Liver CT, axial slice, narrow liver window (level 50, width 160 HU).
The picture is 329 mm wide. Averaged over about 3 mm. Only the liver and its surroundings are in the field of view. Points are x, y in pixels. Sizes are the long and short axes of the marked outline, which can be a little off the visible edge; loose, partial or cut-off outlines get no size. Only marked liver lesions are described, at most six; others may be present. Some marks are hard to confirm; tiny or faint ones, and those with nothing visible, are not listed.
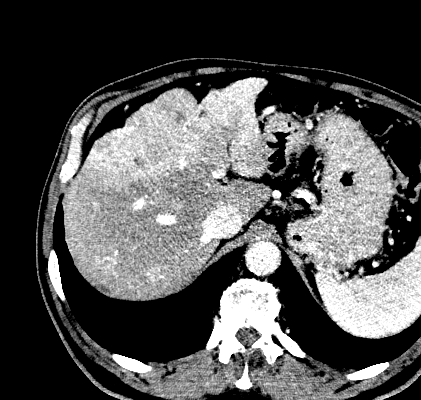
On this image: This slice shows at least three marked liver lesions. (1) Lesion, in the left lobe, at (210, 140). (2) Lesion in the right liver lobe, anteriorly, subcapsular, at (101, 144). (3) 5 mm hypoattenuating lesion in the left hepatic lobe, at (202, 113). At this size, lesion 3 is too small to characterize. Lesion 1's outline is notched, as when neighboring lesions touch.
Conclusion: Multiple liver lesions in both lobes.